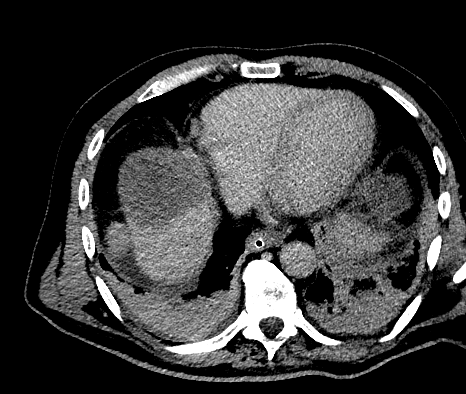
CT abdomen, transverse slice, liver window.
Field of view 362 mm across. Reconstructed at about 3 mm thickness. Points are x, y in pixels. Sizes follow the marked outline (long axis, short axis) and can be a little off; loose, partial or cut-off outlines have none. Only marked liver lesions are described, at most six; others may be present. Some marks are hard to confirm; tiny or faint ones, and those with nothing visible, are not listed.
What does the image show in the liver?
There is a hypoattenuating mass lesion mainly in the right lobe, measuring about 6.8 x 6.2 cm.
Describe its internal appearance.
It measures about 40 HU against about 65 HU in the liver around it.